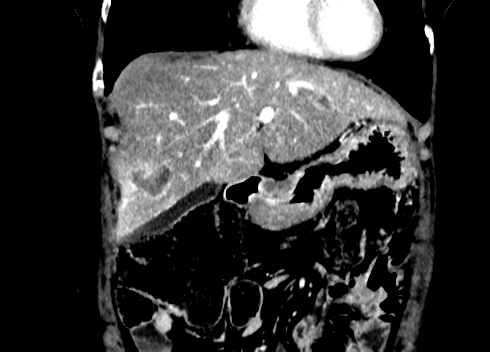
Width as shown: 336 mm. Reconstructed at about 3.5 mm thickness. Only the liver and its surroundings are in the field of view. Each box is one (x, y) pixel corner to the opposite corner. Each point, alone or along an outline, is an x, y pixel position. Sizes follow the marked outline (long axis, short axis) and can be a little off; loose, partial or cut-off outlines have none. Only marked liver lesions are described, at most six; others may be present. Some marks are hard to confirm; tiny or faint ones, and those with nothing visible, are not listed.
CT of the liver, coronal reconstruction, narrow liver window (level 80, width 160 HU).
Two marked liver lesions are seen on this plane. (1) 27 by 17 mm oval hypoattenuating lesion in the right liver lobe, outline 162,166 168,169 170,176 164,189 160,193 152,194 146,192 137,186 132,180 133,175 137,171 151,172 155,169 161,168. (2) Hypoattenuating lesion, in the left hepatic lobe, at (323, 101). Only its margin lies in this plane. Lesion 1's attenuation is about 75 HU; the adjacent liver is about 100 HU. It is heterogeneous, ranging from about 50 to 105 HU.